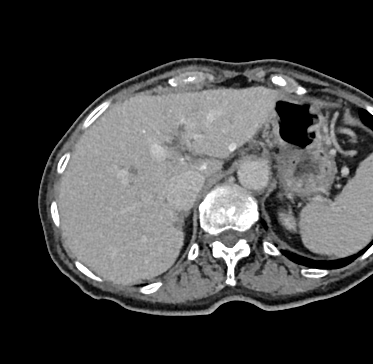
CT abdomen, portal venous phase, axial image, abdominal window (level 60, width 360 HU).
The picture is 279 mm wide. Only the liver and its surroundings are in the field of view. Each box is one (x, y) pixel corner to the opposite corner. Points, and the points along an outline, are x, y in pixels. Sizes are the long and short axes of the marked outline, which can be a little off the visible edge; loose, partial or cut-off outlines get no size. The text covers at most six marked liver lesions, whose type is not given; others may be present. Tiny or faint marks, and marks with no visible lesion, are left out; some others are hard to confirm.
There is a hyperattenuating lesion in the liver, measuring about 6 mm. It is too small to characterize. Location on the image: (229, 145) to (235, 151).